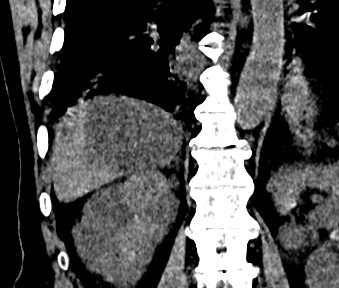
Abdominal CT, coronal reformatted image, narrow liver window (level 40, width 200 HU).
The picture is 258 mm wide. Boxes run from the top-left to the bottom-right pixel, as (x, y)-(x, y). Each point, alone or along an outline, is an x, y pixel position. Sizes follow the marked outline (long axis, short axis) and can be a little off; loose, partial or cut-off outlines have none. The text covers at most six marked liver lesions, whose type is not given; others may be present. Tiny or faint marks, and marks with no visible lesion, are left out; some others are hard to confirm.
On this image: A round focal lesion is seen in the right liver lobe, abutting the liver capsule; it measures about 71 by 61 mm on this plane. Outline: (107, 96) (121, 96) (141, 101) (142, 103) (158, 109) (169, 118) (175, 128) (175, 133) (164, 146) (163, 152) (157, 160) (139, 170) (123, 174) (112, 173) (88, 160) (84, 149) (86, 141) (84, 129) (84, 122) (87, 114) (86, 108) (91, 101) (102, 99).
IMPRESSION: Round focal lesion in the right liver lobe, 7.1 cm on this plane.